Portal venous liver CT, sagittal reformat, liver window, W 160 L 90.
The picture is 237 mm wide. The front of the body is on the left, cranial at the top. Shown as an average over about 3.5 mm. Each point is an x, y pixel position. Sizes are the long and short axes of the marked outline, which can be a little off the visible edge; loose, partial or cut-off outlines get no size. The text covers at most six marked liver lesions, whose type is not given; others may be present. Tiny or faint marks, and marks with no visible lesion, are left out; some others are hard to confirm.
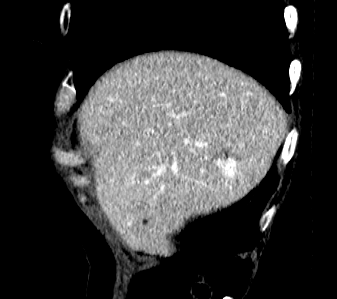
Two marked liver lesions are seen on this plane. (1) 18 by 13 mm hyperattenuating focal lesion in the right lobe, posteriorly, at (228, 166). (2) 4 mm hypoattenuating lesion in the right liver lobe, at (145, 221). At this size, lesion 2 is too small to characterize. Lesion 1 is hyperattenuating to the liver parenchyma by about 50 HU (165 versus 115 HU).